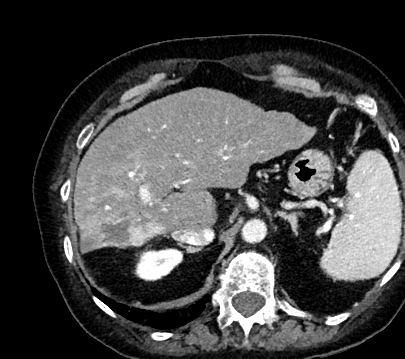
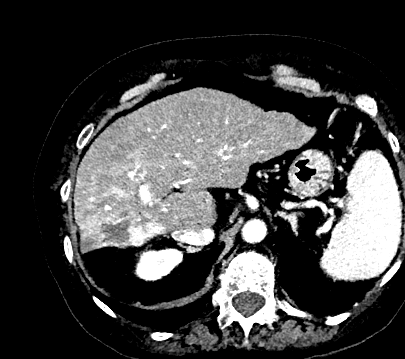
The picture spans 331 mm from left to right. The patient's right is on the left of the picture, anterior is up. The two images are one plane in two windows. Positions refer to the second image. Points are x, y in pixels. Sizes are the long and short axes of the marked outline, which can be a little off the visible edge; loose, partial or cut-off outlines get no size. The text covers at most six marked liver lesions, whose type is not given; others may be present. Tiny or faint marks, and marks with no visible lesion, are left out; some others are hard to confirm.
Liver CT, axial slice, soft-tissue window, then liver window.
Description: This slice shows a hypoattenuating focal lesion in the right liver lobe, about 2.0 x 1.4 cm. It is hypoattenuating to the liver parenchyma by about 55 HU (45 versus 100 HU).
Impression: Hypoattenuating focal lesion, 2.0 cm, in the right liver lobe.